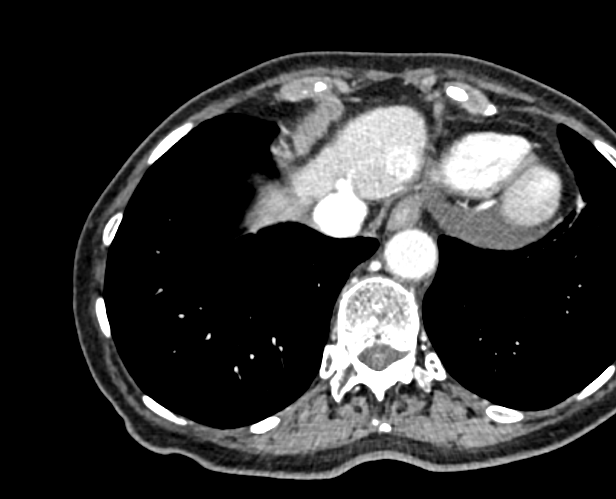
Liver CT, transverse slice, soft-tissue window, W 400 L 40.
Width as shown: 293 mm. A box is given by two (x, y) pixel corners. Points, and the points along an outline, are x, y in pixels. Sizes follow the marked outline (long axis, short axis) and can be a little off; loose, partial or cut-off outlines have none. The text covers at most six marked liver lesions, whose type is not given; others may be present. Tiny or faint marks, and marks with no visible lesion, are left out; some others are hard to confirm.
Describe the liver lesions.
A rounded hyperattenuating lesion is seen in the liver; it measures about 1.5 x 1.3 cm on this slice.
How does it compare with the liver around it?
It is hyperattenuating to the liver parenchyma by about 50 HU (225 versus 175 HU).
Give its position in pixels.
Position: (387, 147)-(414, 176).